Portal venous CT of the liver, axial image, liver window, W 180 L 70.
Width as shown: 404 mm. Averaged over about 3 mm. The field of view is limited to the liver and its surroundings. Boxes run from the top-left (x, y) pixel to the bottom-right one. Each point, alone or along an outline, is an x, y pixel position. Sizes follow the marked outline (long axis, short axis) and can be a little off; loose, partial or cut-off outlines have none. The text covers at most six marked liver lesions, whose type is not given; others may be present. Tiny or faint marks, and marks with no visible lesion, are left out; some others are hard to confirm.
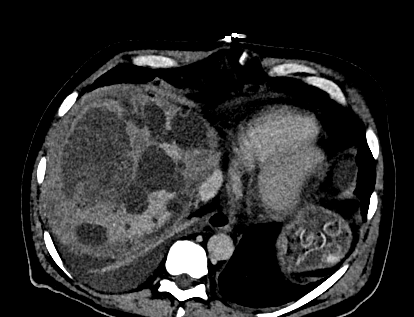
This slice shows five marked areas, which belong to three liver lesions. (1a) Large hypoattenuating part, in the liver, at (98, 171). This slice passes near its upper end. (1b) Hypoattenuating part, in the right hepatic lobe, toward the back, at (93, 236). This slice passes near its upper end. (1c) Hypoattenuating part in the right hepatic lobe, posteriorly, at (127, 243). It is larger on the slices below. (2) Hypoattenuating lesion, 0.4 cm, in the liver, within (153, 218) to (156, 222). (3) 0.4 cm hypoattenuating lesion in the right liver lobe, toward the back, within (126, 224) to (129, 228). At this size, lesions 2 and 3 are too small to characterize. Part 1a measures about 25 HU against about 55 HU in the liver around it. It could be a cluster of lesions or two adjacent lesions that have merged.